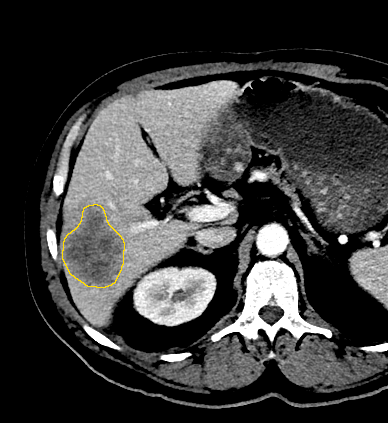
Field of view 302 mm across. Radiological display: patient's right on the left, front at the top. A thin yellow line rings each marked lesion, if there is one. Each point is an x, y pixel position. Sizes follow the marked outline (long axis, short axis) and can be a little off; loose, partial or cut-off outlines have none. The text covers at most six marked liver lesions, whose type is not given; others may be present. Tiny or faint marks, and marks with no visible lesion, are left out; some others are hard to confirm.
Portal venous liver CT, axial image, liver window.
Findings: This slice shows a hypoattenuating, poorly enhancing mass in the right hepatic lobe, about 64 x 48 mm. Its attenuation is about 55 HU; the adjacent liver is about 90 HU.
IMPRESSION: Hypoattenuating, poorly enhancing mass, 6.4 cm, in the right hepatic lobe.